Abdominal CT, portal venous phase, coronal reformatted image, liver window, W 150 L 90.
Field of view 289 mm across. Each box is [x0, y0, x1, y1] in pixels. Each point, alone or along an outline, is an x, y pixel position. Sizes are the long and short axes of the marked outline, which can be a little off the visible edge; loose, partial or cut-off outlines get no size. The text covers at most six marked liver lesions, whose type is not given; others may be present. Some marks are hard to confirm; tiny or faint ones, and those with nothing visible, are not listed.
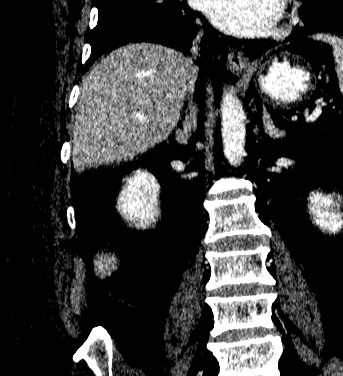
No marked lesion here. Liver attenuation is about 95 HU.